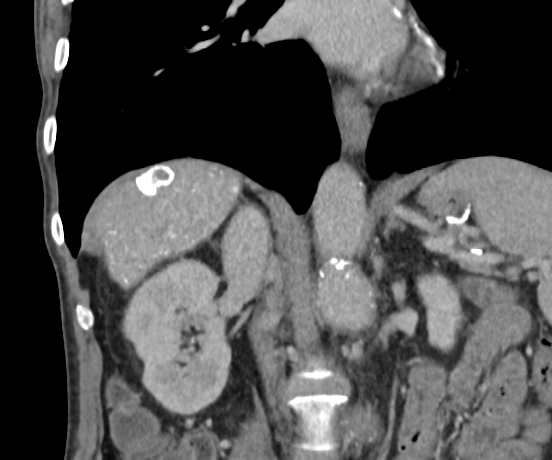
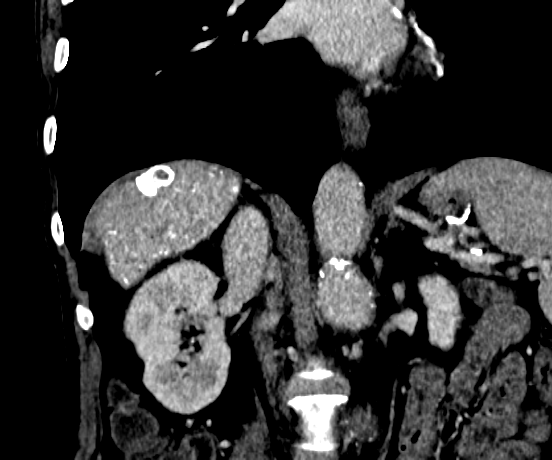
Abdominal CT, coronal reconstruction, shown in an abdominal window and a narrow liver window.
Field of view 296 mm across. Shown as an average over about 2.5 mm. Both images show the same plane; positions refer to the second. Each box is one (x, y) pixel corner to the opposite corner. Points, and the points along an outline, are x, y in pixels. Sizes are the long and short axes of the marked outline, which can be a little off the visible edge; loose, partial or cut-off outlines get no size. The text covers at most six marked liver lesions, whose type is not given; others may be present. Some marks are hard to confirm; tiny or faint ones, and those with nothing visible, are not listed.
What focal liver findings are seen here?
There is a rounded markedly hyperattenuating focal lesion in the right lobe, subcapsular, measuring about 19 by 16 mm.
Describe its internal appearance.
A markedly hyperattenuating focus of over 500 HU lies within it at (143, 181).
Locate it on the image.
Its bounding box is (136, 166) to (169, 196).